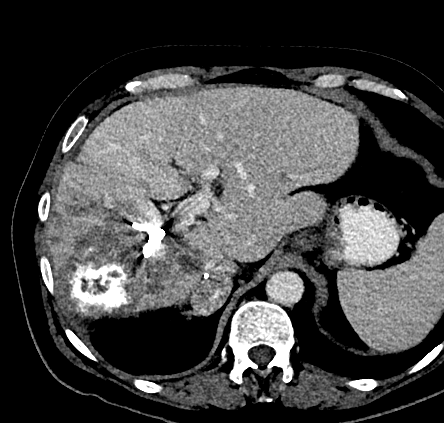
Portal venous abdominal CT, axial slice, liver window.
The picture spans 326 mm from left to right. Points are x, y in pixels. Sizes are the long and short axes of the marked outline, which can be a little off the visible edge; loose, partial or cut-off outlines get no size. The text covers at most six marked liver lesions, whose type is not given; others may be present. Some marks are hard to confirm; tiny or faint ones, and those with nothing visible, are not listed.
On this image: There is a large lesion mostly in the right hepatic lobe, abutting the liver capsule. Position: (120, 275).
IMPRESSION: Large lesion mostly in the right hepatic lobe.